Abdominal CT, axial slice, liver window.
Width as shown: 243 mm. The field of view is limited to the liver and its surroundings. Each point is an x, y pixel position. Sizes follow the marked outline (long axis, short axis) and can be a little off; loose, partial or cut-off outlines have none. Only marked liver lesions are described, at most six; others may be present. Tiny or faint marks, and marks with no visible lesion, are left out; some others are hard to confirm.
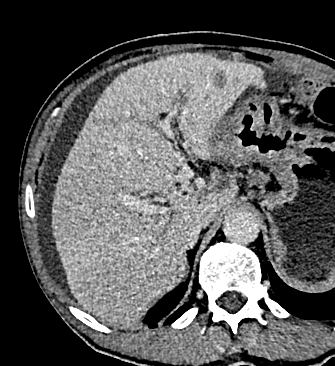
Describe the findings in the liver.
There is a hypoattenuating focal lesion in the left lobe, measuring about 12 by 10 mm.
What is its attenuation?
Its attenuation is about 45 HU; the adjacent liver is about 80 HU.
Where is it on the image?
It lies at (219, 79).